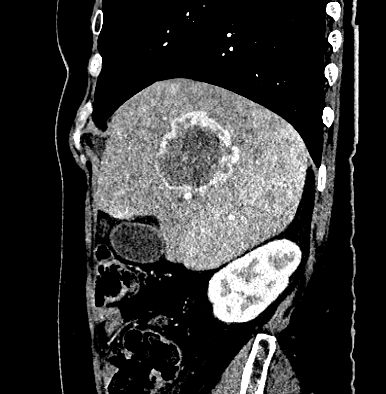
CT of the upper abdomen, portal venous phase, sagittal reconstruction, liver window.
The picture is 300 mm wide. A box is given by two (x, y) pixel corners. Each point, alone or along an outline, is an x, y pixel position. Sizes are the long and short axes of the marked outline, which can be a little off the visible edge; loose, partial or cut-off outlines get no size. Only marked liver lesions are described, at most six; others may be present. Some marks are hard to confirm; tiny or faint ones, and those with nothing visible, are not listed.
{"findings": "This plane shows a large lobulated heterogeneously enhancing lesion in the right hepatic lobe.", "appearance": "It is partially enhancing, ranging from about 20 to 120 HU. It could be a cluster of lesions or two adjacent lesions that have merged.", "position": "(193, 157).", "impression": "Large lobulated heterogeneously enhancing lesion in the right hepatic lobe."}